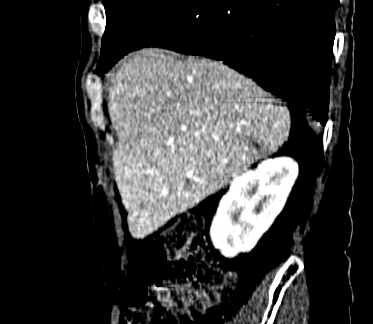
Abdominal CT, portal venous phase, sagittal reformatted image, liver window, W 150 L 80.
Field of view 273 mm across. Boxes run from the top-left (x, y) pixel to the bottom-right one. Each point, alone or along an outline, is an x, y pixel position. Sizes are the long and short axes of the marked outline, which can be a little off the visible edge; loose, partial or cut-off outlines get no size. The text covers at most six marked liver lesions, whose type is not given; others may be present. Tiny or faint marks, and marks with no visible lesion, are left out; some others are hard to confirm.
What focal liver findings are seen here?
Two marked liver lesions are seen on this plane. (1) 1.3 x 1.0 cm hypoattenuating lesion in the right hepatic lobe, within (246, 138) to (261, 151). (2) Hypoattenuating lesion in the right hepatic lobe, at (187, 181).
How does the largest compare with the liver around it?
Lesion 1 measures about 65 HU against about 100 HU in the liver around it.